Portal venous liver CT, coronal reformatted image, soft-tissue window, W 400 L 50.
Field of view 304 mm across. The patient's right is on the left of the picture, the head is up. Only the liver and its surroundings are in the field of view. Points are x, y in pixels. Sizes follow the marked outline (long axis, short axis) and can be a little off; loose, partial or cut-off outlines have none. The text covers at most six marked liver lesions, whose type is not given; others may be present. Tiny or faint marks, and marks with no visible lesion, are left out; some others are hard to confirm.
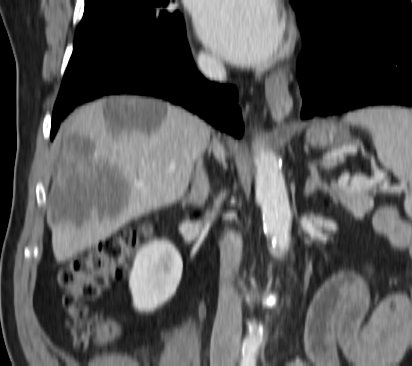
On this image: Two focal liver lesions are marked on this plane. (1) 7.6 x 6.5 cm poorly enhancing, hypoattenuating lesion in the right lobe, at (86, 188). (2) 4.9 x 3.3 cm hypoattenuating mass in the right hepatic lobe, at (123, 114). Lesion 1 is hypoattenuating to the liver parenchyma by about 60 HU (35 versus 95 HU).
Conclusion: Multiple liver lesions in the right lobe, up to 7.6 cm here.